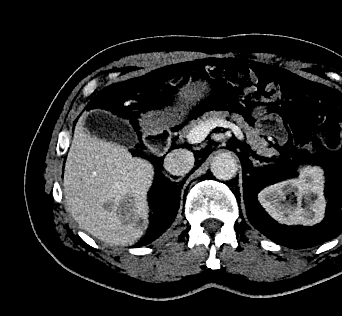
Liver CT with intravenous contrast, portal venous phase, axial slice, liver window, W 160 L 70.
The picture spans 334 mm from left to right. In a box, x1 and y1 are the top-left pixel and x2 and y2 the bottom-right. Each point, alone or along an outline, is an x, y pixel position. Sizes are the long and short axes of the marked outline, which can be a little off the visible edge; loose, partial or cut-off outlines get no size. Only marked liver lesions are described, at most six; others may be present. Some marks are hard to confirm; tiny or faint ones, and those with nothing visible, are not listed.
This slice shows a hypoattenuating lesion in the right lobe, about 45 by 28 mm overall. It measures about 65 HU against about 90 HU in the liver around it. Its outline is notched, as when neighboring lesions touch. Outline: 126,194 129,194 133,196 135,199 136,202 136,216 138,218 141,218 144,222 141,227 136,227 133,223 123,224 116,215 114,210 109,211 106,210 103,207 103,204 107,201 111,201 115,205.